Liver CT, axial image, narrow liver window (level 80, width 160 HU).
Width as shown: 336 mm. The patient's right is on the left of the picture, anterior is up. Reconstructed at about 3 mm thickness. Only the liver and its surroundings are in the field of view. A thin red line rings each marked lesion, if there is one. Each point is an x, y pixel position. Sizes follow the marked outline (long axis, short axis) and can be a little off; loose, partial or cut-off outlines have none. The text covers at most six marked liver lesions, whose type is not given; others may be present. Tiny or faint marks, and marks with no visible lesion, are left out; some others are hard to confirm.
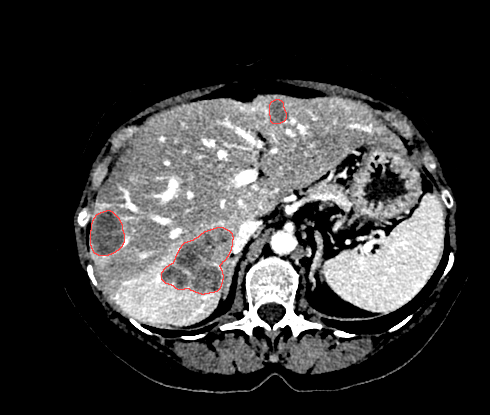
Description: This slice shows three marked liver lesions. (1) 5.6 x 3.9 cm hypoattenuating mass lesion mainly in the right lobe, at (196, 266). (2) 3.1 x 2.3 cm ovoid hypoattenuating lesion in the right lobe, at (107, 236). (3) 1.6 x 1.1 cm oval hypoattenuating lesion in the left lobe, at (277, 112). Lesion 1 is hypoattenuating to the liver parenchyma by about 40 HU (75 versus 115 HU).
IMPRESSION: Three liver lesions in both lobes, the largest 5.6 cm on this slice. All are hypoattenuating to the liver.